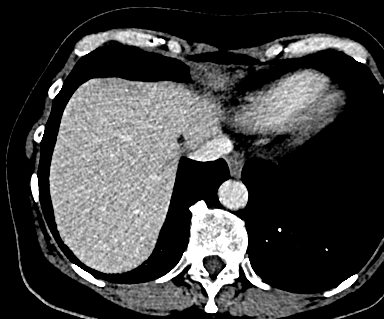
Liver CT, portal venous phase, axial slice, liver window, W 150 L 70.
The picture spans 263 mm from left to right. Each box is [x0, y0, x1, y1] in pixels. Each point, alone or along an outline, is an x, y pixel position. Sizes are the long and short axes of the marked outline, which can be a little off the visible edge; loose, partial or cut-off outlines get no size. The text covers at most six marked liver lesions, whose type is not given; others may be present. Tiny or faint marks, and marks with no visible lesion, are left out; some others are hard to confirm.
FINDINGS: There is a hypoattenuating lesion in the liver, measuring about 6 mm. At this size it is too small to characterize. It lies within [177, 135, 184, 143].
Summary: Hypoattenuating lesion, 6 mm, in the liver.